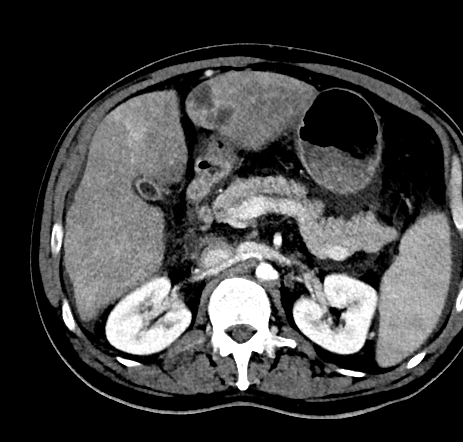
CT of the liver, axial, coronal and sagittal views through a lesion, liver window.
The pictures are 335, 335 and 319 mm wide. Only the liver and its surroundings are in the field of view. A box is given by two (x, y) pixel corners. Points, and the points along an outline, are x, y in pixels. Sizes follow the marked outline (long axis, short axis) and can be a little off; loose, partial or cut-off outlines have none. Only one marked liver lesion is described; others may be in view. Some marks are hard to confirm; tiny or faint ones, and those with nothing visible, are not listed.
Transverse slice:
A mildly hypoattenuating focal lesion is seen in the liver. It measures about 50 HU against about 65 HU in the liver around it. It lies at (173, 172).
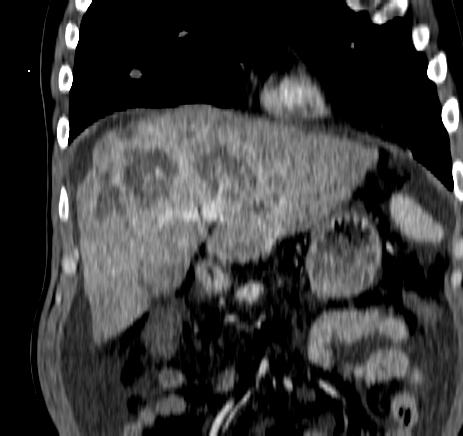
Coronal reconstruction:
Location on the image: (169, 275).
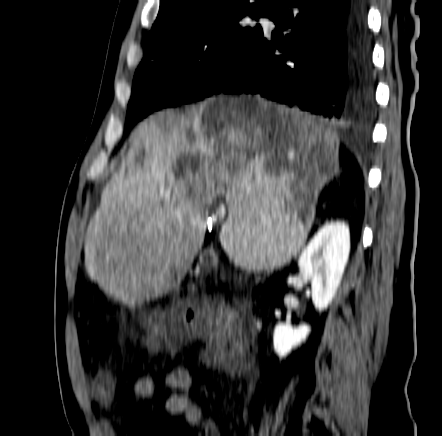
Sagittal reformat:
Location on the image: (173, 275).
Summary: Mildly hypoattenuating focal lesion in the liver.